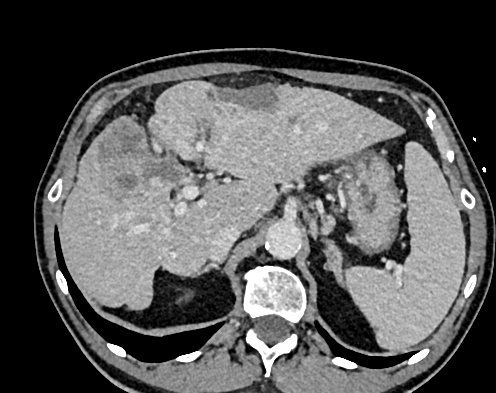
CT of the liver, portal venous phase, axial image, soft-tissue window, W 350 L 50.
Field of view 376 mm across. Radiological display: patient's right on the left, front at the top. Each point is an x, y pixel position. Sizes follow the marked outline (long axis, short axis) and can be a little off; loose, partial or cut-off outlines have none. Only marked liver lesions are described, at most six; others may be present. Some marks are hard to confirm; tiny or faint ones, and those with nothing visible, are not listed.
On this image: One marked liver lesion appears as two separate parts on this slice. (1a) Hypoattenuating part, 6.8 x 5.5 cm overall, mostly in the right hepatic lobe, abutting the liver capsule, at (129, 162). (1b) Lobulated poorly enhancing, hypoattenuating part in the left liver lobe, abutting the liver capsule, 5.4 x 2.0 cm overall, at (258, 97). Part 1a is hypoattenuating to the liver parenchyma by about 35 HU (65 versus 100 HU). It is partially enhancing, ranging from about 30 to 100 HU. Its outline is notched, as when neighboring lesions touch.